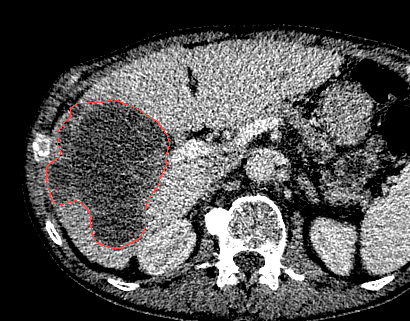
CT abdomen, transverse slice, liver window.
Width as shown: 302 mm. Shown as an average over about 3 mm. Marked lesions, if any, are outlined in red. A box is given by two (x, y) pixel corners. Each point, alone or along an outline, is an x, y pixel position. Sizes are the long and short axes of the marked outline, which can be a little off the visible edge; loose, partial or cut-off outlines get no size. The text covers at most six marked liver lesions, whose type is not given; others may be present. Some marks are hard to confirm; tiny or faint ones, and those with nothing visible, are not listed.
There is a hypoattenuating mass lesion in the right liver lobe, measuring about 110 x 94 mm. Its attenuation is about 35 HU; the adjacent liver is about 85 HU.